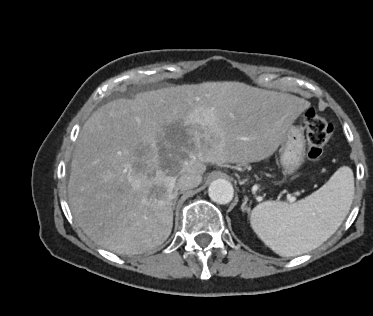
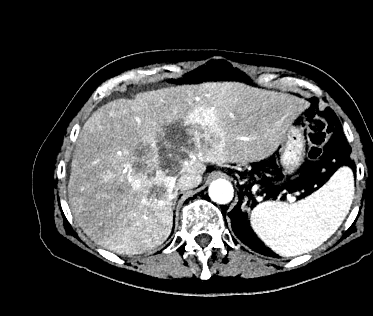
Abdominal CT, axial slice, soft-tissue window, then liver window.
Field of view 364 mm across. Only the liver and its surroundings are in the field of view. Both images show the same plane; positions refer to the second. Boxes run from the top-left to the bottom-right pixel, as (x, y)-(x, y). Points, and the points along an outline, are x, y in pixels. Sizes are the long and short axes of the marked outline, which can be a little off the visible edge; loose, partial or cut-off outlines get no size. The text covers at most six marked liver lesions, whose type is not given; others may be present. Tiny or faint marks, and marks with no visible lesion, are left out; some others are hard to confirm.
This slice shows two marked areas that join into one lesion outside it. (1a) Heterogeneous part in the liver, 9.6 x 5.3 cm overall, outline (196, 108) (205, 108) (210, 111) (218, 125) (224, 146) (221, 156) (209, 161) (195, 152) (173, 176) (157, 171) (153, 178) (147, 179) (135, 174) (132, 164) (135, 158) (133, 152) (137, 144) (143, 142) (153, 146) (165, 124) (177, 119) (182, 119) (186, 124) (189, 113). (1b) Hypoattenuating part mainly in the right lobe, at (158, 191). Part 1a is heterogeneous, ranging from about 30 to 115 HU. Its outline is notched, as when neighboring lesions touch.